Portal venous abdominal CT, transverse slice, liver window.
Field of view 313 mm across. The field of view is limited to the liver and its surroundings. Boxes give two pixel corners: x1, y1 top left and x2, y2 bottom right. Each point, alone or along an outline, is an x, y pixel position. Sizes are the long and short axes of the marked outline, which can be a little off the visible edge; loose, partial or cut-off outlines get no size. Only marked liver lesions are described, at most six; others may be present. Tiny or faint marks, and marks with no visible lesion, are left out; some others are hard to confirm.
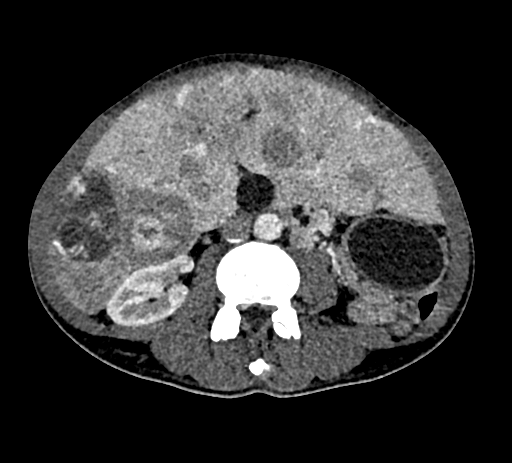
This slice shows at least five marked areas, which belong to at least four liver lesions. (1) Hypoattenuating mass lesion, 91 x 56 mm, in the right lobe, within x1=48 y1=171 x2=195 y2=266. (2a) Hypoattenuating part in the liver, at (279, 147). This slice passes near its upper end. (3) Mildly hypoattenuating lesion in the right liver lobe, at (93, 291). (2b) Lobulated hypoattenuating part in the liver, at (190, 169). It is larger on the slices below. (4) Hypoattenuating lesion in the left liver lobe, at (367, 180). It is larger on the slices below. Lesion 1 measures about 70 HU against about 105 HU in the liver around it. It is partially enhancing, ranging from about 35 to 120 HU.